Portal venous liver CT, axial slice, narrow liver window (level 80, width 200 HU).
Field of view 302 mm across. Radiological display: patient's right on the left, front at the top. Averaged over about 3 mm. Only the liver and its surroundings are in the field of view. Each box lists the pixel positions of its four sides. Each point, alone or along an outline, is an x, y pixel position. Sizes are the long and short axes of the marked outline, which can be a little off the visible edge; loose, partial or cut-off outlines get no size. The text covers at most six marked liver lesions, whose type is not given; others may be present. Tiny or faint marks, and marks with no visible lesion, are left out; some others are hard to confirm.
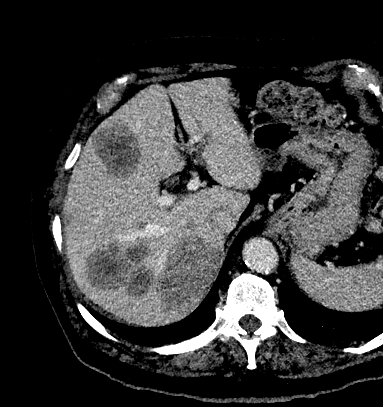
On this image: This slice shows two marked liver lesions. (1) Hypoattenuating mass lesion mostly in the right hepatic lobe, 110 x 52 mm overall, within left=86, top=234, right=223, bottom=310. (2) 44 x 34 mm hypoattenuating, poorly enhancing mass in the right lobe, anteriorly, within left=92, top=124, right=141, bottom=177. Lesion 1 is hypoattenuating to the liver parenchyma by about 40 HU (60 versus 100 HU). It could be a cluster of lesions or two adjacent lesions that have merged.
Summary: Multiple liver lesions in the right lobe, up to 11.0 cm here.